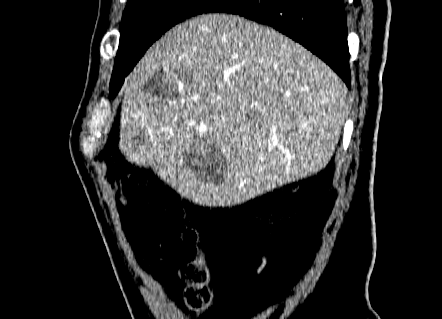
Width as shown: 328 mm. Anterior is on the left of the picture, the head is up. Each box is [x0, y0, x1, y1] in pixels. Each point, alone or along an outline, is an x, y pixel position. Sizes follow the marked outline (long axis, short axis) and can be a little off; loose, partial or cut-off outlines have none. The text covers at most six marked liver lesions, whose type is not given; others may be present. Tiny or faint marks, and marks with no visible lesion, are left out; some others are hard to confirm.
CT of the upper abdomen, portal venous phase, sagittal reformatted image, liver window, W 200 L 60.
{"findings": "This plane shows two marked liver lesions. (1) Hypoattenuating, poorly enhancing mass, 3.7 x 3.0 cm, in the right liver lobe, within [184, 137, 226, 183]. (2) Hypoattenuating mass in the right liver lobe, at (166, 85).", "appearance": "Lesion 1's attenuation is about 50 HU; the adjacent liver is about 85 HU.", "impression": "Multiple liver lesions in the right lobe."}